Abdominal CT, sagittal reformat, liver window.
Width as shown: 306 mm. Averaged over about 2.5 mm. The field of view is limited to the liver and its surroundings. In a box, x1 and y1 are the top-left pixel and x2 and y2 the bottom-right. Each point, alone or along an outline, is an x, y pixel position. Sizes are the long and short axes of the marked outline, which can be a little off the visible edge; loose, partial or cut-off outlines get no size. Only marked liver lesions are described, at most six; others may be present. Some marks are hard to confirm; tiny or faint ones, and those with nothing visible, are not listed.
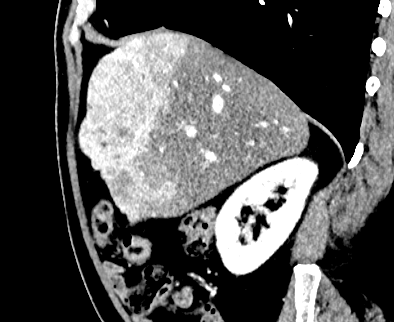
- Findings: Large lesion in the liver, subcapsular.
- Position: It lies at (130, 95).
- Impression: Large lesion in the liver on this plane.